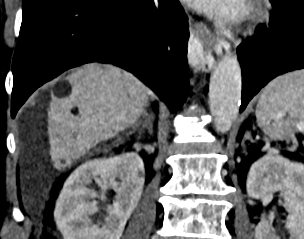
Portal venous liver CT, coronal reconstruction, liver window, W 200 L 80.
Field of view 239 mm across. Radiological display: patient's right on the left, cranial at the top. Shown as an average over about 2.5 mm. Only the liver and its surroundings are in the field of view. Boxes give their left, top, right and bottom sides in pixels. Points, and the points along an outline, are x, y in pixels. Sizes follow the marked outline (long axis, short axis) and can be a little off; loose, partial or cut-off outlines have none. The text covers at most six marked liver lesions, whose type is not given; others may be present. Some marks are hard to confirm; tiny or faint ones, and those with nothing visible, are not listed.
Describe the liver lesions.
Three marked liver lesions are seen on this plane. (1) 1.6 x 1.5 cm hypoattenuating focal lesion in the right liver lobe, within left=52, top=79, right=71, bottom=97. (2) Hypoattenuating focal lesion, 0.8 x 0.6 cm, in the right hepatic lobe, within left=71, top=107, right=78, bottom=115. (3) Hypoattenuating lesion, 0.4 cm, in the right lobe, within left=61, top=159, right=64, bottom=162. Lesions 2 and 3 are too small to characterize.
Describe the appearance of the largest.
Lesion 1 measures about 10 HU against about 90 HU in the liver around it. Its margin is well defined.